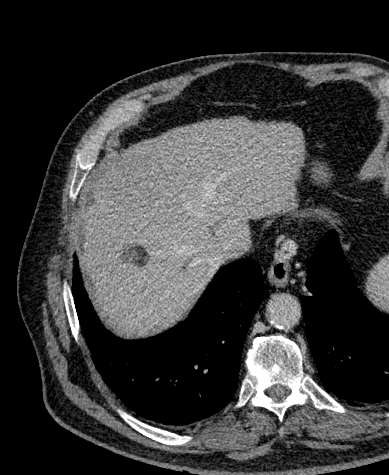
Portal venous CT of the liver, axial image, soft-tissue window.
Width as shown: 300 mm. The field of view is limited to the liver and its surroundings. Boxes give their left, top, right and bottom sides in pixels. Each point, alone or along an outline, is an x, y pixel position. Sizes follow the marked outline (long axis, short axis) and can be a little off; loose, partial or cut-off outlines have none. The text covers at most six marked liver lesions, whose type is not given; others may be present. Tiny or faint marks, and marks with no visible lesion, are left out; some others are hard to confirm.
FINDINGS: A hypoattenuating lesion is seen in the right lobe; it measures about 22 by 18 mm on this slice. It measures about 10 HU against about 80 HU in the liver around it. It is well defined. Outline: (127, 244) (139, 245) (144, 249) (146, 252) (146, 261) (143, 265) (139, 266) (122, 261) (121, 253) (123, 247).
IMPRESSION: Hypoattenuating lesion in the right lobe, 2.2 cm on this slice.